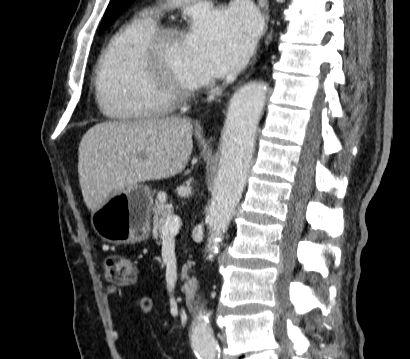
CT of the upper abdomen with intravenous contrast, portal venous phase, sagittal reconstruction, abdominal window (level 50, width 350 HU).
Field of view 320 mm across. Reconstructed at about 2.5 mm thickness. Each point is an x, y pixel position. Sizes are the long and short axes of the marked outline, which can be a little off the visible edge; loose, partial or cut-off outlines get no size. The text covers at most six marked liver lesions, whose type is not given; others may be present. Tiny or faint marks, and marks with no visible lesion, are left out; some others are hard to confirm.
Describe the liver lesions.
Hypoattenuating lesion in the left lobe, about 0.9 cm.
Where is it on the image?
Location on the image: (142, 155).